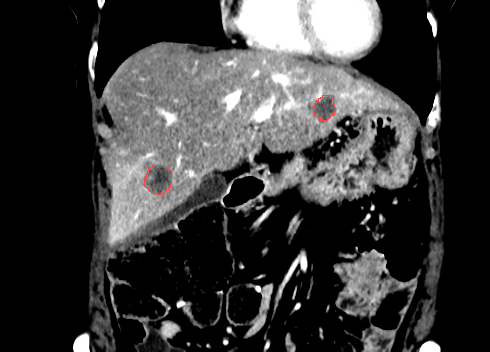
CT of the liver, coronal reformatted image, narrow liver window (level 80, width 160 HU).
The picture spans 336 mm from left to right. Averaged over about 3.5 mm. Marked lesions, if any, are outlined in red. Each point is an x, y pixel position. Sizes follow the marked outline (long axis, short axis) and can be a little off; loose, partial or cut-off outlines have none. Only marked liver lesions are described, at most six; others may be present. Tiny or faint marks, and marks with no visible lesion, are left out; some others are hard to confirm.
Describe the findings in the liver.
Two marked liver lesions are seen on this plane. (1) Rounded hypoattenuating lesion, 20 x 17 mm, in the right hepatic lobe, at (158, 180). (2) 17 x 14 mm hypoattenuating focal lesion in the left lobe, at (324, 107).
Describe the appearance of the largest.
Lesion 1's attenuation is about 55 HU; the adjacent liver is about 100 HU.